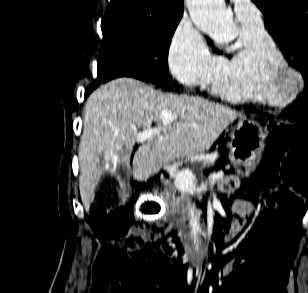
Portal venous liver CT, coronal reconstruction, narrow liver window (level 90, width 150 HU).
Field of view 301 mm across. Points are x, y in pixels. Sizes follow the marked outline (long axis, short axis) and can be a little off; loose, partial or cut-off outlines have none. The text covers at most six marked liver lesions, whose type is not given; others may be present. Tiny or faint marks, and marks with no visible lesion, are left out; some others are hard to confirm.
Description: This plane shows a hypoattenuating focal lesion in the right liver lobe. It measures about 90 HU against about 110 HU in the liver around it. Location on the image: (125, 150).
Summary: Hypoattenuating focal lesion in the right liver lobe on this plane.